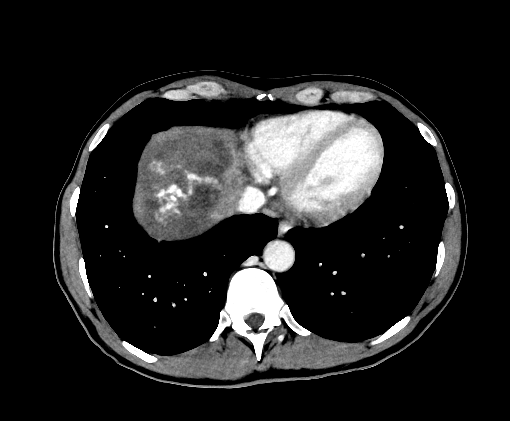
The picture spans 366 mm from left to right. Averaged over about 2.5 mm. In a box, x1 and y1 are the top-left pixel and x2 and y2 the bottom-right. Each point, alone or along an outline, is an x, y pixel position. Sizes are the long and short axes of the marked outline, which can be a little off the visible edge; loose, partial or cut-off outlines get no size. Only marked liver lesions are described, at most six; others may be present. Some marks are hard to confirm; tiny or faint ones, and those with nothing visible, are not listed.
CT of the upper abdomen, portal venous phase, transverse slice, narrow liver window (level 70, width 180 HU).
A large mass with heterogeneous enhancement is seen in the liver. This slice passes near its upper end. It enhances only in part, measuring from about 30 to 115 HU. Location on the image: (186, 178).